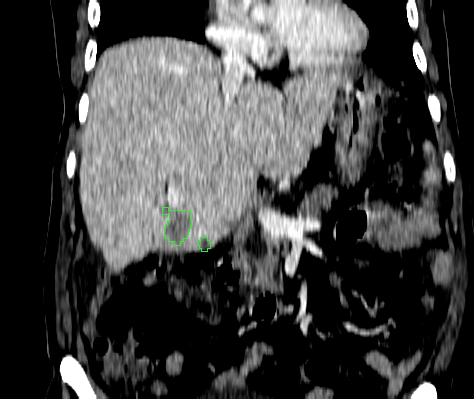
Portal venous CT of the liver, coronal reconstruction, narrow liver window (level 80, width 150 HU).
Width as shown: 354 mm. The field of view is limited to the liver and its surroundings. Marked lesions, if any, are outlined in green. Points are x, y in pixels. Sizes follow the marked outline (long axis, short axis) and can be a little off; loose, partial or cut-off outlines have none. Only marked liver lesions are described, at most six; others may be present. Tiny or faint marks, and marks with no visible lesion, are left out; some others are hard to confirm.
Findings: Two marked liver lesions are seen on this plane. (1) Lobulated hypoattenuating lesion, 30 x 21 mm overall, in the liver, at (178, 226). (2) 10 x 8 mm poorly enhancing, hypoattenuating lesion in the liver, subcapsular, at (204, 244). Lesion 1 measures about 70 HU against about 100 HU in the liver around it. It may consist of adjoining lesions.
Impression: Multiple liver lesions, up to 3.0 cm here.